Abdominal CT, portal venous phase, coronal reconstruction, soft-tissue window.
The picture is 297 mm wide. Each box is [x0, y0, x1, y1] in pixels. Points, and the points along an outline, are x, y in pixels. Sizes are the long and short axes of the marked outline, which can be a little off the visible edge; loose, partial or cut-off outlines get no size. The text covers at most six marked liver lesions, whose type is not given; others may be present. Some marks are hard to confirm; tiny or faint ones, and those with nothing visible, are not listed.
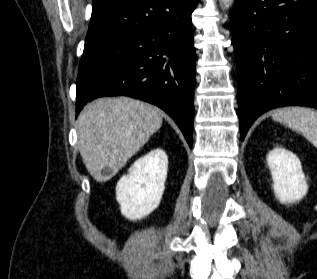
On this image: There is a round hypoattenuating lesion in the right liver lobe, measuring about 1.2 x 1.0 cm. It is hypoattenuating to the liver parenchyma by about 75 HU (20 versus 95 HU). It is well circumscribed. Its outline runs through 104,166 108,166 112,170 112,172 107,176 103,176 101,174 101,170.
Conclusion: Round hypoattenuating lesion in the right liver lobe, 1.2 cm on this plane.